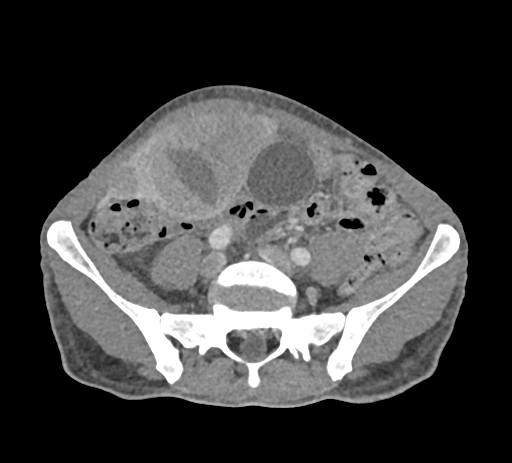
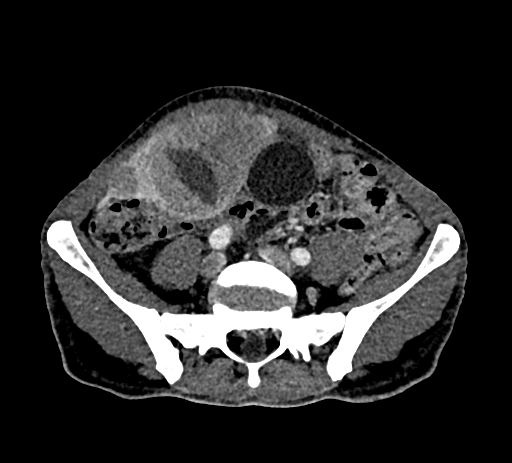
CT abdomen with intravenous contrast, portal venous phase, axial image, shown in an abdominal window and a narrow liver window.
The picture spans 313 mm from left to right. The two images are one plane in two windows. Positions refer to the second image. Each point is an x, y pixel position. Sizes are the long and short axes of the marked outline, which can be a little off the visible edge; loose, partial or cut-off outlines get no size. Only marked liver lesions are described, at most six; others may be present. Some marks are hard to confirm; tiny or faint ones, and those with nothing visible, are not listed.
This slice shows two marked liver lesions. (1) Oval lesion, 7.8 x 5.9 cm, in the liver, at (196, 165). (2) Rounded hypoattenuating focal lesion, 1.9 x 1.6 cm, in the right lobe, at (123, 180). Lesion 1 enhances only in part, measuring from about 30 to 95 HU.